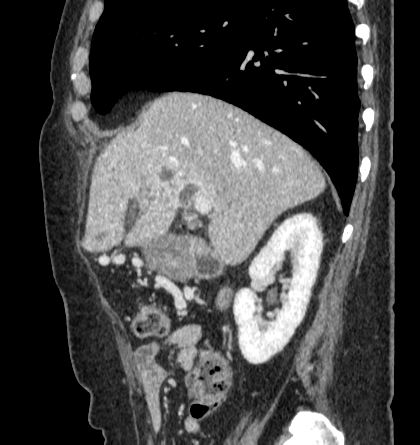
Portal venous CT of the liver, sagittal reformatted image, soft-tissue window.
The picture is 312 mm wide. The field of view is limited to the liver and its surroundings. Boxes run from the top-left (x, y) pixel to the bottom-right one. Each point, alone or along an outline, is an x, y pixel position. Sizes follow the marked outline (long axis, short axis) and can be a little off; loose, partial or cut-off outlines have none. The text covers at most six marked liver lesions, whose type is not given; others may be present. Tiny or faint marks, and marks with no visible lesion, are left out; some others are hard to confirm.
- Findings: This plane shows three marked liver lesions. (1) 1.3 x 0.9 cm hypoattenuating focal lesion in the right hepatic lobe, within (182, 185) to (196, 197). (2) Round hypoattenuating focal lesion, 1.0 x 1.0 cm, in the liver, within (160, 167) to (173, 180). (3) 0.9 x 0.6 cm hypoattenuating focal lesion in the liver, within (95, 233) to (107, 239).
- Appearance: Lesion 1 measures about 35 HU against about 125 HU in the liver around it. Its margin is well defined.
- Impression: Multiple liver lesions, up to 1.3 cm here. All are hypoattenuating to the liver.